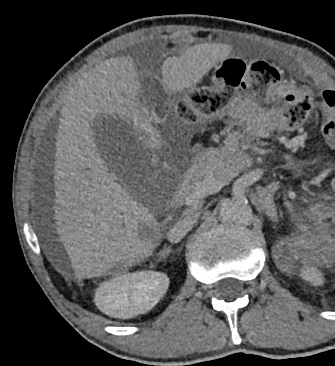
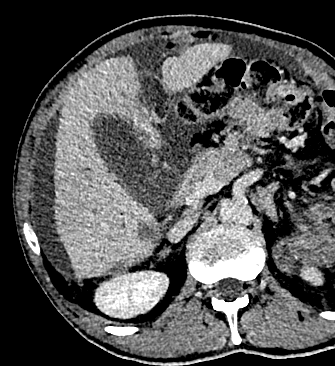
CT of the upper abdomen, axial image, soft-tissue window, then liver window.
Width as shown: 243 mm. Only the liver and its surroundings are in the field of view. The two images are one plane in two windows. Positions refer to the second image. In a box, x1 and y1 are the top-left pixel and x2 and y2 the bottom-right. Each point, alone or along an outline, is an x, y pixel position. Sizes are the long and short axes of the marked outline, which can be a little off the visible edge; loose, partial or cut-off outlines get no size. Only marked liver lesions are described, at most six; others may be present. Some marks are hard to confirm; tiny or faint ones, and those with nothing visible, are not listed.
Findings: A rounded hypoattenuating lesion is seen in the right liver lobe; it measures about 1.5 x 1.4 cm on this slice. It is hypoattenuating to the liver parenchyma by about 40 HU (35 versus 75 HU). Outline: 140,224 147,224 155,229 156,236 153,240 144,241 138,237 137,230.
IMPRESSION: Rounded hypoattenuating lesion in the right liver lobe, up to 1.5 cm here.